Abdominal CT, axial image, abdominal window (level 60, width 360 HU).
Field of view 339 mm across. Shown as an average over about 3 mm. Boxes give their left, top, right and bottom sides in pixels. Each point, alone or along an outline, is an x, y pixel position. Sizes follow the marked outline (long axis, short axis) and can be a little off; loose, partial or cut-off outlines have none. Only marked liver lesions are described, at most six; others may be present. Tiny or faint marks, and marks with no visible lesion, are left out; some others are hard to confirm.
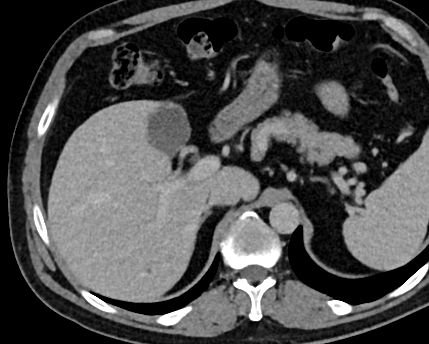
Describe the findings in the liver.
There is a hypoattenuating lesion in the right liver lobe, toward the back, measuring about 0.4 cm. It is too small to characterize.
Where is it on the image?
Its bounding box is left=147, top=268, right=151, bottom=273.